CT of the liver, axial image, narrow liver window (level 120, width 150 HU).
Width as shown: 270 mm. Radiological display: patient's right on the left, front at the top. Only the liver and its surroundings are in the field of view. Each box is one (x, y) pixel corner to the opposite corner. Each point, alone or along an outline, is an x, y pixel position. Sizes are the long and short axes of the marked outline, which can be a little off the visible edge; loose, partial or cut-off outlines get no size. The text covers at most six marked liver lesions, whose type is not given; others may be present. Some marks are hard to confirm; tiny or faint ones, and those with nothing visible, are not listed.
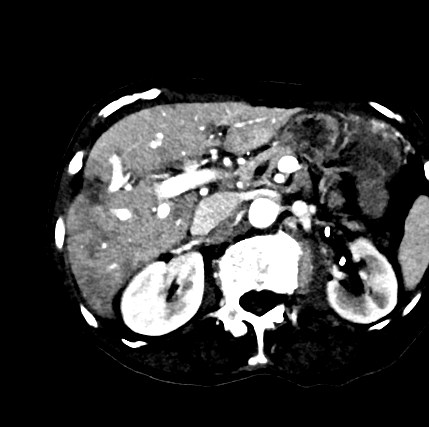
{"findings": "Hypoattenuating lesion in the liver, about 18 by 16 mm.", "appearance": "It measures about 80 HU against about 125 HU in the liver around it.", "position": "Its bounding box is (83, 176) to (107, 204).", "impression": "Hypoattenuating lesion in the liver, up to 1.8 cm here."}